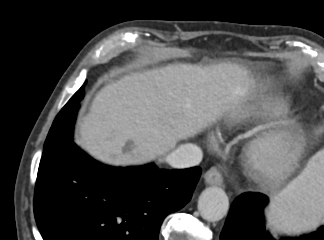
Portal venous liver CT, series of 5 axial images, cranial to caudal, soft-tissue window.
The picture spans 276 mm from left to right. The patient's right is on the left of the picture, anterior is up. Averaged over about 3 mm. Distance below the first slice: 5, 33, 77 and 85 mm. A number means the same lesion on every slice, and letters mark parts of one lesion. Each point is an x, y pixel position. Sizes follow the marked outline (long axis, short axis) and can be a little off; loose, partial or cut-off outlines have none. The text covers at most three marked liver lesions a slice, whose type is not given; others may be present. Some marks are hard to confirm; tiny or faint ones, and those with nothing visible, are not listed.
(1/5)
Two focal liver lesions are marked on this slice. (1) Hypoattenuating focal lesion, 1.3 x 1.0 cm, in the liver, at (129, 146). (2) 0.8 cm hyperattenuating lesion in the liver, at (237, 91). Lesion 1 is hypoattenuating to the liver parenchyma by about 65 HU (25 versus 90 HU). It is well defined.
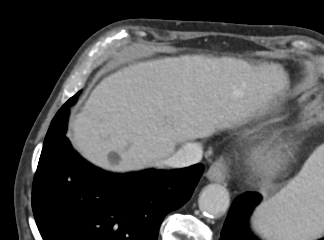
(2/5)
At least two marked liver lesions are seen on this slice. (3) Rounded hypoattenuating lesion, 1.3 x 1.1 cm, in the liver, at (114, 158). (2) Hyperattenuating focal lesion, in the liver, at (237, 93). Lesion 3's attenuation is about 10 HU; the adjacent liver is about 95 HU. Its margin is well defined.
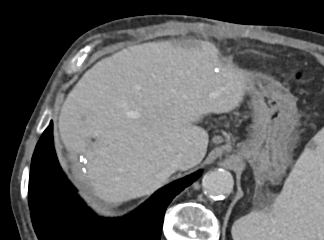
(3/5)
(4) A hypoattenuating lesion is seen in the liver; it measures about 0.5 cm on this slice. It is too small to characterize. Position: (92, 140).
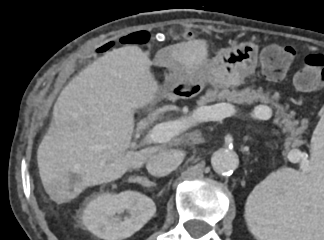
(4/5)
This slice shows two marked areas that join into one lesion outside it. (5a) 1.4 x 1.3 cm hypoattenuating, poorly enhancing part in the liver, at (73, 179). (5b) Mildly hypoattenuating part in the liver, at (54, 188). Part 5a's attenuation is about 45 HU; the adjacent liver is about 90 HU.
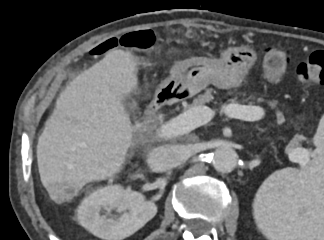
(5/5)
(5) A hypoattenuating focal lesion is seen in the liver. It is hypoattenuating to the liver parenchyma by about 25 HU (70 versus 95 HU). Location on the image: (58, 188).
Summary: Five marked liver lesions are seen on these slices.